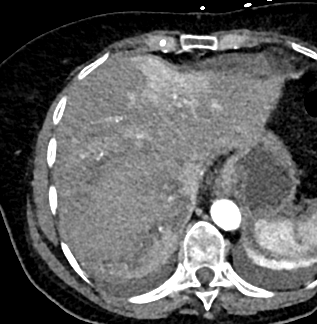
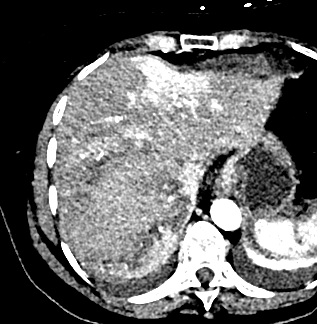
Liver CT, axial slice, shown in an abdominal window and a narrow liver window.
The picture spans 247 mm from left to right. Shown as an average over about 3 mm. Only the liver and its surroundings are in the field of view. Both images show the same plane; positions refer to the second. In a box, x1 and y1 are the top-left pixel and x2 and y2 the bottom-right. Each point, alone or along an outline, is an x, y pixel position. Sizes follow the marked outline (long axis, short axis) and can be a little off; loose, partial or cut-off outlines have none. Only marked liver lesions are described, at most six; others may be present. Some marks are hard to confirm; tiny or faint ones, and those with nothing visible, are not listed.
{"findings": "A large heterogeneous mass lesion is seen mostly in the right hepatic lobe.", "position": "(120, 205).", "impression": "Large heterogeneous mass lesion mostly in the right hepatic lobe on this slice."}